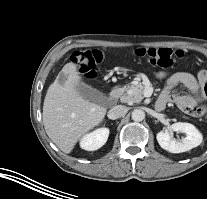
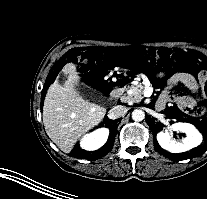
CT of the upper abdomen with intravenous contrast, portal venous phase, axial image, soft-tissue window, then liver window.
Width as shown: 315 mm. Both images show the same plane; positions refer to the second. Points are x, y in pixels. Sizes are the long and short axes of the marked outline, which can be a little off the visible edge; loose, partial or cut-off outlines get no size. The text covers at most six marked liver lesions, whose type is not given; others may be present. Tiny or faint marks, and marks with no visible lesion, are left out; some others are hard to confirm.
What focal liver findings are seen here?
There is a hypoattenuating, poorly enhancing focal lesion in the right lobe, measuring about 21 x 17 mm.
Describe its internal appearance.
It is hypoattenuating to the liver parenchyma by about 60 HU (50 versus 110 HU).